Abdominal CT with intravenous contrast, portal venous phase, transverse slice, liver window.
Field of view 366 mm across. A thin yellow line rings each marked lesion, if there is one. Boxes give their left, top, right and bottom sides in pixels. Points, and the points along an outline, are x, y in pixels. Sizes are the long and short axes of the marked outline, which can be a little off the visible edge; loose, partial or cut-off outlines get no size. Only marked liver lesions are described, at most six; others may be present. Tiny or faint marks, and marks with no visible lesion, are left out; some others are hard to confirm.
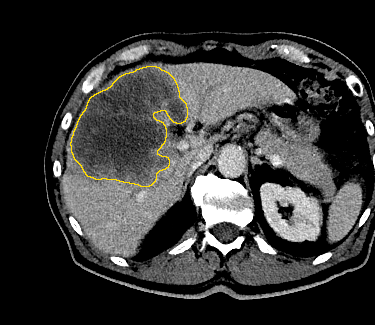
{"findings": "Hypoattenuating, poorly enhancing lesion mostly in the right hepatic lobe, about 126 by 99 mm.", "appearance": "Its attenuation is about 40 HU; the adjacent liver is about 85 HU.", "impression": "Hypoattenuating, poorly enhancing lesion mostly in the right hepatic lobe, up to 12.6 cm here."}